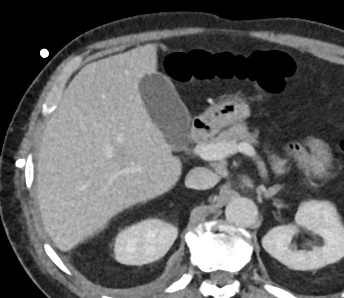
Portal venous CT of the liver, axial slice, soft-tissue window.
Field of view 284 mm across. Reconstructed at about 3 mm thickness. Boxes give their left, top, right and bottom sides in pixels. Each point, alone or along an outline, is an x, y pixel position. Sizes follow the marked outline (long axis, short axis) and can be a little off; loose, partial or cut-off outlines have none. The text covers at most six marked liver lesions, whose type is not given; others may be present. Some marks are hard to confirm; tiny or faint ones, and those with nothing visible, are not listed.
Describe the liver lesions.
There is a hypoattenuating focal lesion in the right liver lobe. It is larger on the slices below.
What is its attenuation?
It is hypoattenuating to the liver parenchyma by about 25 HU (80 versus 105 HU).
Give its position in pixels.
It lies at (121, 156).